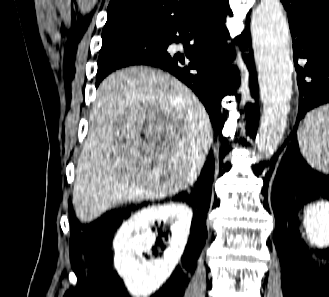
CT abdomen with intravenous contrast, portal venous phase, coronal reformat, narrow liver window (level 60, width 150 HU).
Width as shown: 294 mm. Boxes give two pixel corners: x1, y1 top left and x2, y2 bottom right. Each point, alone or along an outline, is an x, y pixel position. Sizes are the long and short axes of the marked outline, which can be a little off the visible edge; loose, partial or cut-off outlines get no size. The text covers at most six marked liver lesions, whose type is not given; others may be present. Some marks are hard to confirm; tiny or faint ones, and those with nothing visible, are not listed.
{"findings": "This plane shows a slightly hypoattenuating lesion in the right liver lobe, about 86 x 71 mm.", "appearance": "It measures about 80 HU against about 95 HU in the liver around it.", "position": "It lies within x1=114 y1=101 x2=190 y2=191.", "impression": "Slightly hypoattenuating lesion in the right liver lobe, 8.6 cm on this plane."}